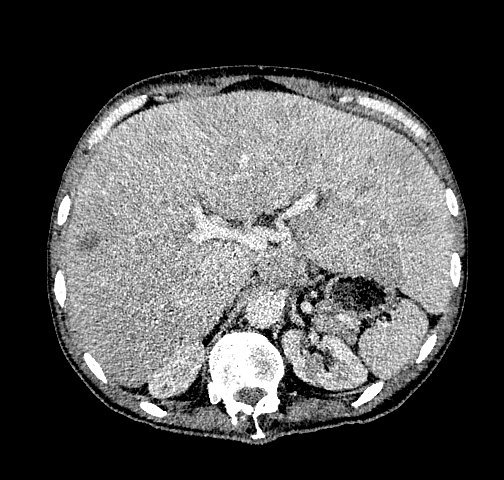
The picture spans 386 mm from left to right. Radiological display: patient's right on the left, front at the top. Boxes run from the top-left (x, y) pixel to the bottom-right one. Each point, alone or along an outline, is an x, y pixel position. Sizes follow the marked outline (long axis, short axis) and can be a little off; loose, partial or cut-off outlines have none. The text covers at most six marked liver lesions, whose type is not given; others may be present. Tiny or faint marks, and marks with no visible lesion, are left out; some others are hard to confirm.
CT abdomen, axial slice, narrow liver window (level 40, width 180 HU).
On this image: This slice shows at least three marked liver lesions. (1) Slightly hypoattenuating focal lesion, in the left liver lobe, at (279, 115). (2) Slightly hypoattenuating lesion in the left lobe, at (306, 155). (3) 20 x 14 mm ovoid hypoattenuating lesion in the right lobe, within (76, 231) to (100, 251). Lesion 1 measures about 70 HU against about 80 HU in the liver around it.
Impression: Multiple liver lesions in both lobes. All are hypoattenuating to the liver.